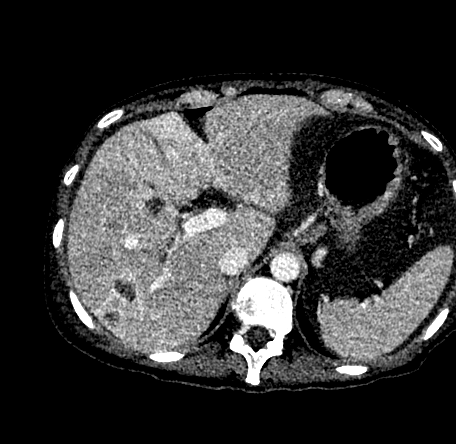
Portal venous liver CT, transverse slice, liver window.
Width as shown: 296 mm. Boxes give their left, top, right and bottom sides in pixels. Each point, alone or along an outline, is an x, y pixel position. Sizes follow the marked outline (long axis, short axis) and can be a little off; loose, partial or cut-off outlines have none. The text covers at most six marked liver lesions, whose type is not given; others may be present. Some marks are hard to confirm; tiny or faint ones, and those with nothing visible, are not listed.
Description: Three focal liver lesions are marked on this slice. (1) 1.6 x 1.0 cm poorly enhancing, hypoattenuating lesion in the right hepatic lobe, posteriorly, outline (119, 280) (127, 281) (132, 284) (134, 291) (132, 299) (128, 299) (117, 290) (116, 282). (2) Rounded poorly enhancing, hypoattenuating focal lesion, 1.2 x 1.2 cm, in the right hepatic lobe, outline (153, 197) (158, 197) (164, 202) (162, 210) (156, 215) (150, 213) (146, 206) (146, 201). (3) Hypoattenuating lesion, in the right lobe, toward the back, at (111, 317). It is larger on the slices below. Lesion 1 is hypoattenuating to the liver parenchyma by about 60 HU (60 versus 120 HU). Its margin is well defined.
Conclusion: Multiple liver lesions in the right lobe, up to 1.6 cm here. All are hypoattenuating to the liver.